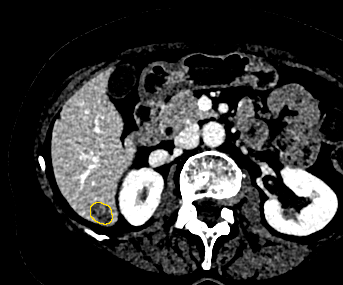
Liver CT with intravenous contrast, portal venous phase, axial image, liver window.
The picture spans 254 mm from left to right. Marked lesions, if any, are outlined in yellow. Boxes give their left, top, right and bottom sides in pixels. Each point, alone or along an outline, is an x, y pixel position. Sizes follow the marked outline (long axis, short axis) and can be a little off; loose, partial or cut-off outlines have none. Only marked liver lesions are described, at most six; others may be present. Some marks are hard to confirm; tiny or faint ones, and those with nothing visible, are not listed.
On this image: Hypoattenuating focal lesion in the right lobe, posteriorly, about 18 x 14 mm. Its attenuation is about 70 HU; the adjacent liver is about 125 HU.
IMPRESSION: Hypoattenuating focal lesion in the right lobe, 1.8 cm on this slice.